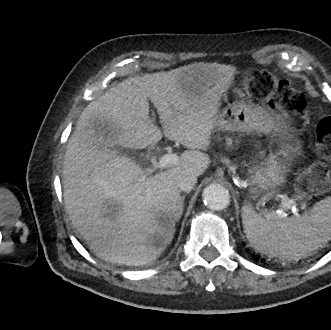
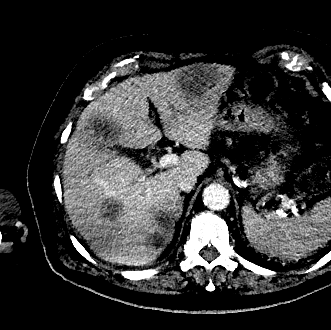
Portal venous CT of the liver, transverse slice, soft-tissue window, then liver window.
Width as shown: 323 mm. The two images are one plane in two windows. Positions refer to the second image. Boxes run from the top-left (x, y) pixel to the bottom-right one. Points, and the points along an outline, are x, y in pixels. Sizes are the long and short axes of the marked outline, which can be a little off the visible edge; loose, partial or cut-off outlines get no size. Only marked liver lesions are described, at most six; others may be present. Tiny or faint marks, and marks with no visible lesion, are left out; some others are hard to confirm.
Findings: There are at least four marked areas on this slice; they are parts of at least three liver lesions. (1) Ovoid hypoattenuating, poorly enhancing mass lesion, 46 x 34 mm, in the left liver lobe, subcapsular, within (177, 64) to (223, 100). (2) 38 x 31 mm poorly enhancing, hypoattenuating mass in the right hepatic lobe, within (85, 113) to (121, 150). (3a) 45 x 26 mm poorly enhancing, hypoattenuating part mainly in the right lobe, subcapsular, within (147, 204) to (177, 248). (3b) Rounded hypoattenuating, poorly enhancing part, 24 x 23 mm, in the right lobe, within (100, 198) to (122, 221). Lesion 1 measures about 35 HU against about 70 HU in the liver around it.
Impression: Multiple liver lesions in both lobes, up to 4.6 cm here. All are hypoattenuating to the liver.